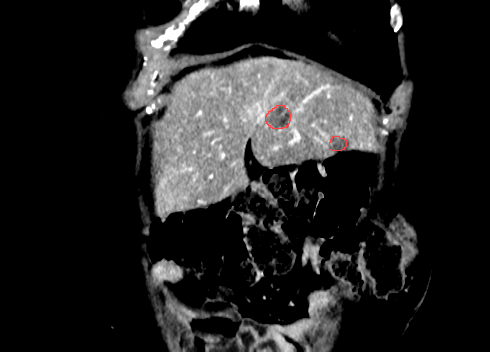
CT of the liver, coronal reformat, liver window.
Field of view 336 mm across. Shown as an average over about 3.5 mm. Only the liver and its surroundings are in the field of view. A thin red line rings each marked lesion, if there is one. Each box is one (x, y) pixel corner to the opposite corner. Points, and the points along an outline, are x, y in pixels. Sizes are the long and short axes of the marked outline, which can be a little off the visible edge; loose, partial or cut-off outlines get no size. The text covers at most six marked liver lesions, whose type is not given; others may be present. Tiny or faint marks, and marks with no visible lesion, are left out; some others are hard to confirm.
{"findings": "Two marked liver lesions are seen on this plane. (1) Round hypoattenuating lesion, 1.7 x 1.5 cm, in the left hepatic lobe, at (279, 117). (2) Hypoattenuating lesion, 1.2 x 1.0 cm, in the left liver lobe, at (336, 144).", "appearance": "Lesion 1 measures about 70 HU against about 105 HU in the liver around it.", "impression": "Two liver lesions in the left lobe, the largest 1.7 cm on this plane."}